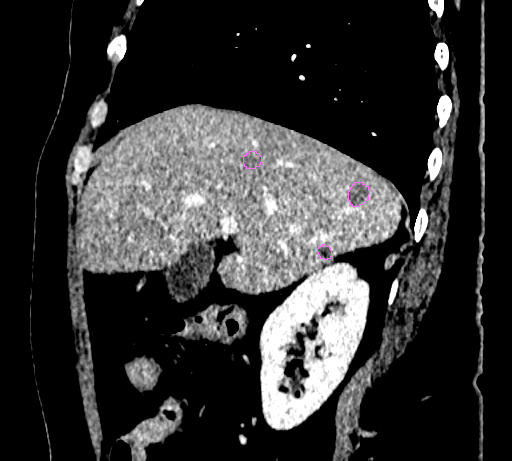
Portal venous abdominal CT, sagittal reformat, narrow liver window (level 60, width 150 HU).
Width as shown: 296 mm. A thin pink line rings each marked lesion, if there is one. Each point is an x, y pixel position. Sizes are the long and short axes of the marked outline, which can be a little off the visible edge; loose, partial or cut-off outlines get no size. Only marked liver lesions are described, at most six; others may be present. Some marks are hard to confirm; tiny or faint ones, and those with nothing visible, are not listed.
{"findings": "Three marked liver lesions are seen on this plane. (1) Hypoattenuating, poorly enhancing lesion, 1.4 x 1.1 cm, in the right liver lobe, at (358, 194). (2) 1.0 x 0.9 cm round faintly hypoattenuating lesion in the right hepatic lobe, at (251, 160). (3) Hypoattenuating lesion, 0.8 cm, in the right hepatic lobe, at (324, 252).", "appearance": "Lesion 1's attenuation is about 50 HU; the adjacent liver is about 85 HU.", "impression": "Multiple liver lesions in the right lobe, up to 1.4 cm here. All are hypoattenuating to the liver."}